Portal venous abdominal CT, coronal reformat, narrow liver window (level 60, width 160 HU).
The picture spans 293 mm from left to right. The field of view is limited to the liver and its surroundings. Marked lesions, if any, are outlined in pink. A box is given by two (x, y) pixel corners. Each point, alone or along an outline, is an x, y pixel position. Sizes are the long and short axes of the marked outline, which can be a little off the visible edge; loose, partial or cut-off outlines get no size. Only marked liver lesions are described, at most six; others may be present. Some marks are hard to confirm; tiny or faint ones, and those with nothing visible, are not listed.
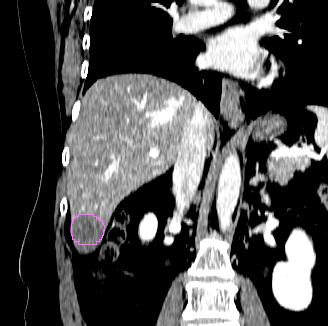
{"findings": "A rounded hypoattenuating lesion is seen in the right liver lobe, abutting the liver capsule; it measures about 29 by 29 mm on this plane.", "appearance": "Its attenuation is about 50 HU; the adjacent liver is about 75 HU.", "impression": "Rounded hypoattenuating lesion, 2.9 cm, in the right liver lobe."}